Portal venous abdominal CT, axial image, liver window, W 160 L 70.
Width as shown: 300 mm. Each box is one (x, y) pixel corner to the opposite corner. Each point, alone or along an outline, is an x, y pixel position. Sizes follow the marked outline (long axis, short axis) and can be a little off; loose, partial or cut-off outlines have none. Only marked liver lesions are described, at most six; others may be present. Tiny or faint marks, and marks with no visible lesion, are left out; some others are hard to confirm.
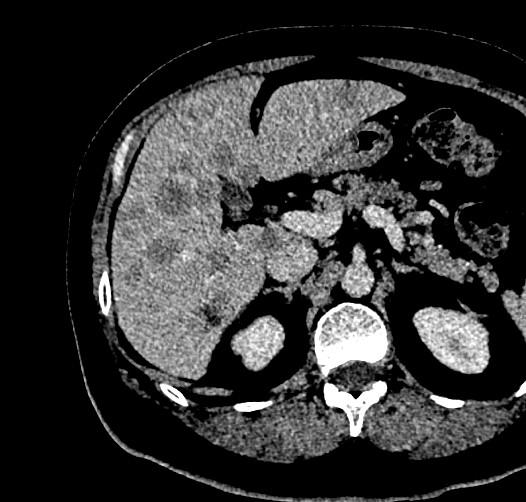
Findings: There are at least nine marked areas on this slice; they are parts of at least seven liver lesions. (1a) Hypoattenuating part, 38 x 22 mm overall, in the right hepatic lobe, within (150, 178) to (214, 216). (2) Hypoattenuating, poorly enhancing focal lesion, in the right hepatic lobe, at (209, 315). (3) 21 x 15 mm ovoid hypoattenuating lesion in the right lobe, within (146, 238) to (181, 263). (1b) Hypoattenuating part, in the right lobe, at (217, 259). (4) Faintly hypoattenuating lesion, in the left liver lobe, at (344, 96). This slice passes near its lower end. (1c) Hypoattenuating part in the right liver lobe, at (132, 214). Part 1a is hypoattenuating to the liver parenchyma by about 20 HU (60 versus 80 HU). Its outline is notched, as when neighboring lesions touch.
Conclusion: Multiple liver lesions in both lobes. All are hypoattenuating to the liver.